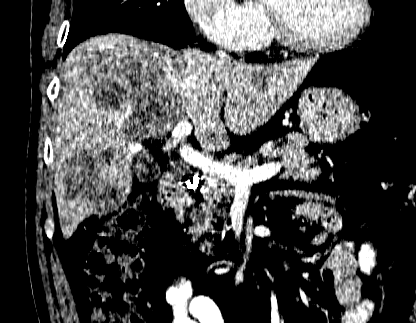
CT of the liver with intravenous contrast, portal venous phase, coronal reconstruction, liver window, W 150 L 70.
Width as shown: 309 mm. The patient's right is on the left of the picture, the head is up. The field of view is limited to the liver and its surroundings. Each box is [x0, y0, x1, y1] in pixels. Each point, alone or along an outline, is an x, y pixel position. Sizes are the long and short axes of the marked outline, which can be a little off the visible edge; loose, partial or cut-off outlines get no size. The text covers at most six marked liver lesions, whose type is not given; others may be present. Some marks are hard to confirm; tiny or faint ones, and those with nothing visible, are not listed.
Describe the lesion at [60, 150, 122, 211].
Lobulated hypoattenuating mass lesion in the right hepatic lobe, about 5.2 x 4.4 cm overall. It is hypoattenuating to the liver parenchyma by about 30 HU (55 versus 85 HU). It enhances only in part, measuring from about 20 to 85 HU. Its outline is notched, as when neighboring lesions touch.
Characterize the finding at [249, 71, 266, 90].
Oval hypoattenuating lesion in the left liver lobe, about 1.6 x 1.2 cm. It is hypoattenuating to the liver parenchyma by about 35 HU (60 versus 95 HU).
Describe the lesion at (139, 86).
Large lobulated hypoattenuating lesion mostly in the right hepatic lobe. Its attenuation is about 60 HU; the adjacent liver is about 95 HU. It is partially enhancing, ranging from about 25 to 95 HU. It may consist of adjoining lesions.